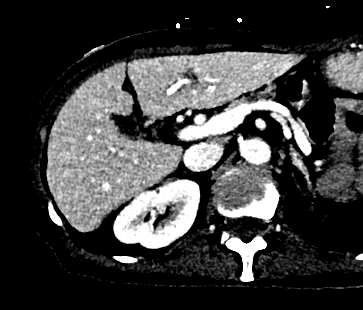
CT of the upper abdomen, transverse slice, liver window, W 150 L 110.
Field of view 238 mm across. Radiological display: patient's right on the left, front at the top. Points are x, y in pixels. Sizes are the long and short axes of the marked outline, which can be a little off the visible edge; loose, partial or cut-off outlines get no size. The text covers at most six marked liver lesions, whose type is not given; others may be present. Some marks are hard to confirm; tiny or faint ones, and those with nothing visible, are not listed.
FINDINGS: This slice shows an oval hypoattenuating lesion in the liver, about 10 by 6 mm. Position: (190, 76).
Impression: Oval hypoattenuating lesion in the liver, up to 1.0 cm here.